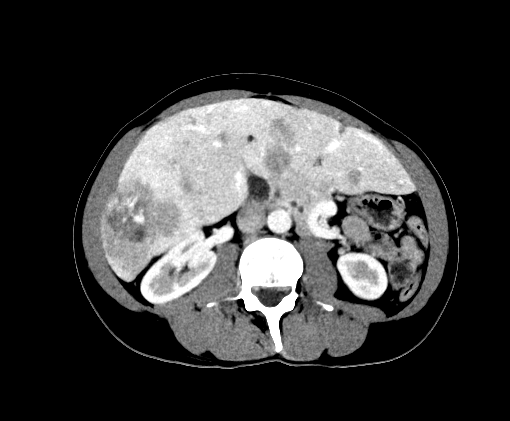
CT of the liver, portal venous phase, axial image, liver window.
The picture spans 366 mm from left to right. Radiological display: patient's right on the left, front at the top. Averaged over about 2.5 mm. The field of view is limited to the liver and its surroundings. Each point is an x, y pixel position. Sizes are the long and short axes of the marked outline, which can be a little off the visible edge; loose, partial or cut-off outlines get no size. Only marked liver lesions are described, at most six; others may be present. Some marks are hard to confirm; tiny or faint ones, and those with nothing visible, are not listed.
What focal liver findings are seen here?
Five marked liver lesions are seen on this slice. (1) 53 x 42 mm hypoattenuating lesion in the right hepatic lobe, at (134, 214). (2) Lobulated hypoattenuating lesion, 41 x 19 mm overall, mostly in the left hepatic lobe, at (278, 159). (3) 11 x 10 mm rounded hypoattenuating focal lesion in the left hepatic lobe, at (354, 176). (4) Ovoid hypoattenuating focal lesion, in the right lobe, at (187, 186). This slice passes near its lower end. (5) 6 mm hypoattenuating lesion in the liver, at (223, 137). Lesion 5 is too small to characterize.
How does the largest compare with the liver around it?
Lesion 1's attenuation is about 90 HU; the adjacent liver is about 110 HU. It enhances unevenly, from about 60 to 120 HU.